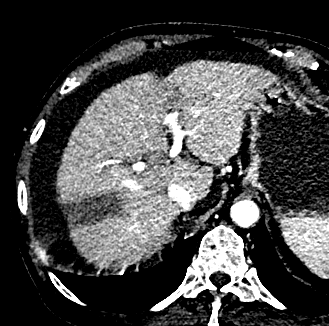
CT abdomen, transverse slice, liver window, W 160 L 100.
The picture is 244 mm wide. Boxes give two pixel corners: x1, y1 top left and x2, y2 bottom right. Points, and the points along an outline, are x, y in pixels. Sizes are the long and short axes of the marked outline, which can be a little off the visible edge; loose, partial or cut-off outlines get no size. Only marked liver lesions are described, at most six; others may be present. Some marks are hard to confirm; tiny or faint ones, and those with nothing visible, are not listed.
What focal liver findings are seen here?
Hypoattenuating mass in the right lobe, about 4.6 x 2.3 cm.
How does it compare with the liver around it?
It is hypoattenuating to the liver parenchyma by about 55 HU (70 versus 125 HU).
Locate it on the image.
Location on the image: x1=63 y1=192 x2=123 y2=226.